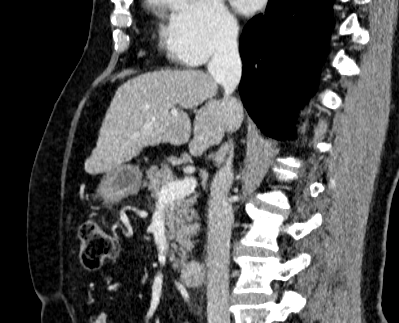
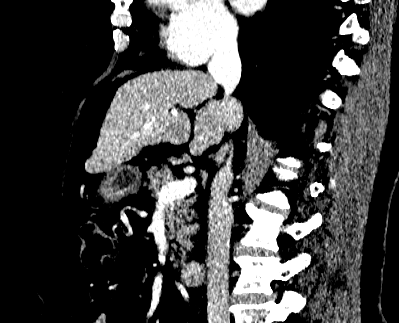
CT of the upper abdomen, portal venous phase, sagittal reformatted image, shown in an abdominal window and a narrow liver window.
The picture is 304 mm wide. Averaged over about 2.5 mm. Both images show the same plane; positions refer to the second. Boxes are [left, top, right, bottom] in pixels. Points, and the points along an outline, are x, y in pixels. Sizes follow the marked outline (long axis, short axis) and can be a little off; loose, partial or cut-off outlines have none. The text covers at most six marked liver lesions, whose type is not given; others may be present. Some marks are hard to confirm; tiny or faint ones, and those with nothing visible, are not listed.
Findings: There is a hypoattenuating lesion in the liver, measuring about 1.2 x 0.9 cm. Its attenuation is about 80 HU; the adjacent liver is about 100 HU. Its edge follows 178,125 183,126 185,129 185,136 181,139 176,138 174,136 174,130.
Summary: Hypoattenuating lesion, 1.2 cm, in the liver.